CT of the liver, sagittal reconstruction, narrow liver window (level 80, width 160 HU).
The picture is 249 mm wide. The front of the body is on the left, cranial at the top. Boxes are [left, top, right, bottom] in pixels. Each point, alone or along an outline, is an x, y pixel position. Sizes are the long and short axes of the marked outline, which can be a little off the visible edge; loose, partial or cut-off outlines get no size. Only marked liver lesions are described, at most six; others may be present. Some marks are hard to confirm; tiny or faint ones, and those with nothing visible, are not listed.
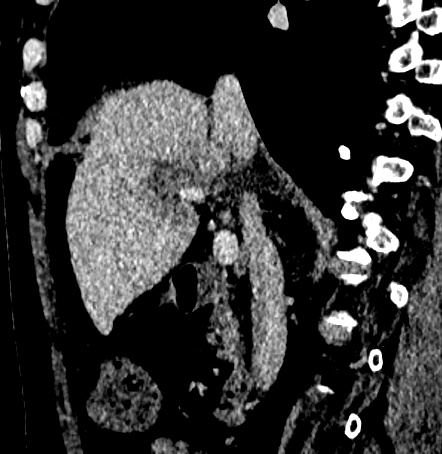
Description: There is a hypoattenuating lesion mostly in the left hepatic lobe. It is hypoattenuating to the liver parenchyma by about 25 HU (65 versus 90 HU). It is heterogeneous, ranging from about 30 to 110 HU. Location on the image: (173, 185).
Summary: Hypoattenuating lesion mostly in the left hepatic lobe.